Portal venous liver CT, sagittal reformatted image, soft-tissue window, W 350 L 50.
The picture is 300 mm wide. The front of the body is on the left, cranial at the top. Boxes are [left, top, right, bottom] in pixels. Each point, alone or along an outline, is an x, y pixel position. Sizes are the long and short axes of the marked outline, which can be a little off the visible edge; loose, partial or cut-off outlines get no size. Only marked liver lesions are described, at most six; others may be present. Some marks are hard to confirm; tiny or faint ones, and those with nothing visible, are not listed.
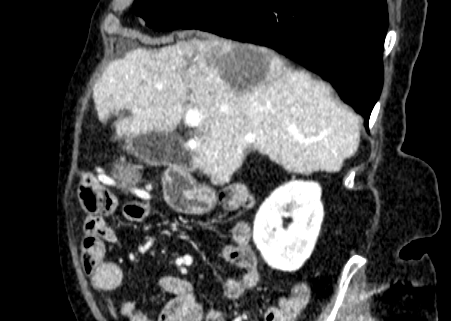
- Findings: This plane shows a hypoattenuating lesion in the right hepatic lobe, abutting the liver capsule, about 41 x 34 mm.
- Appearance: It is hypoattenuating to the liver parenchyma by about 95 HU (50 versus 145 HU). It is partially enhancing, ranging from about 30 to 90 HU.
- Position: 224,44 247,45 248,47 256,48 257,50 262,51 267,56 268,70 264,80 246,94 234,94 220,76 218,69 208,61 211,48 215,45.
- Impression: Hypoattenuating lesion in the right hepatic lobe, up to 4.1 cm here.